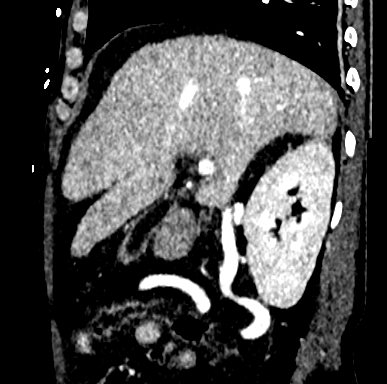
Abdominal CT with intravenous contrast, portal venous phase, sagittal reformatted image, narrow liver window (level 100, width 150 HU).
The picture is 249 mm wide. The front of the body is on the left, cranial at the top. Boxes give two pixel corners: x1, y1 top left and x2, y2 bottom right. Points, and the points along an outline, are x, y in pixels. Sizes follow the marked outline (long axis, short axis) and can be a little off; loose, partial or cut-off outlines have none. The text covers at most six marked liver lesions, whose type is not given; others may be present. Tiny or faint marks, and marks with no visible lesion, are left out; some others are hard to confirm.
On this image: A hypoattenuating lesion is seen in the liver; it measures about 0.7 cm on this plane. It is too small to characterize. Position: x1=148 y1=51 x2=158 y2=60.
Impression: Hypoattenuating lesion, 7 mm, in the liver.